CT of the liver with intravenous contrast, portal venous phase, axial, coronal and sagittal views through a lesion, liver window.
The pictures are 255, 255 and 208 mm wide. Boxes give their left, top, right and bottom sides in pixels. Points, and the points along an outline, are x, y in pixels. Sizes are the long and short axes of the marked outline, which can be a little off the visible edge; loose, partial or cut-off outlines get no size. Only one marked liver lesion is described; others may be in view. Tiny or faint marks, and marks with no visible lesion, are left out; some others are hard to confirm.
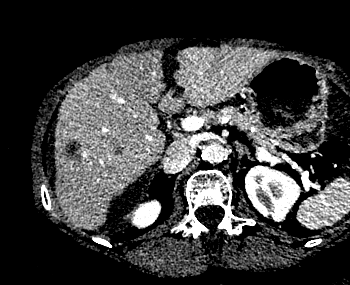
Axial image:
Round hypoattenuating lesion in the right hepatic lobe, about 1.5 x 1.3 cm. It measures about 70 HU against about 120 HU in the liver around it. Location on the image: left=64, top=141, right=81, bottom=160.
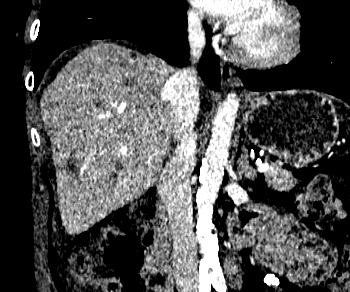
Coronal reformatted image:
1.4 x 1.3 cm. Location on the image: left=64, top=158, right=80, bottom=174.
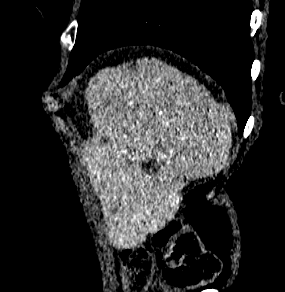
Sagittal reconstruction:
1.5 x 1.3 cm. It lies within left=141, top=158, right=160, bottom=174.
Summary: The lesion spans 13 mm transverse, 15 mm anteroposterior and 13 mm craniocaudal, volume about 1.3 mL.